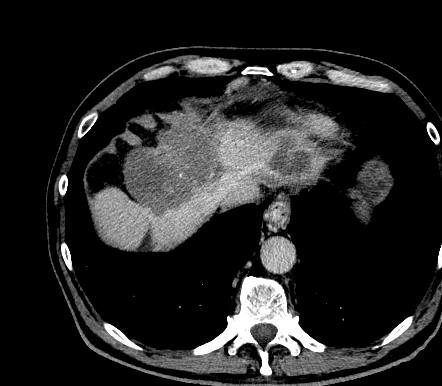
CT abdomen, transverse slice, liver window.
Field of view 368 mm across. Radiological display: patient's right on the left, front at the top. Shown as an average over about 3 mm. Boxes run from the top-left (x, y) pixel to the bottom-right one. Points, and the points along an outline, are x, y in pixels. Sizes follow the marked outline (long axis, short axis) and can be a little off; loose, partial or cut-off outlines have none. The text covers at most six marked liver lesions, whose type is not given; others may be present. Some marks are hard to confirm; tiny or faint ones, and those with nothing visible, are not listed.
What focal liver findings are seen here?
This slice shows two marked areas that join into one lesion outside it. (1a) Large hypoattenuating part, in the liver, at (159, 182). (1b) 39 by 33 mm rounded hypoattenuating part in the left lobe, outline 283,134 293,135 311,156 310,168 307,172 305,172 298,177 284,178 272,170 268,165 269,160 273,153 276,139 278,136.
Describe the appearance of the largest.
Part 1a measures about 45 HU against about 80 HU in the liver around it.